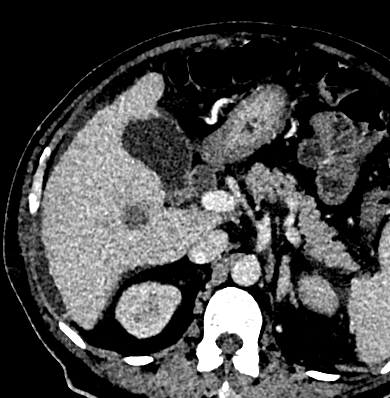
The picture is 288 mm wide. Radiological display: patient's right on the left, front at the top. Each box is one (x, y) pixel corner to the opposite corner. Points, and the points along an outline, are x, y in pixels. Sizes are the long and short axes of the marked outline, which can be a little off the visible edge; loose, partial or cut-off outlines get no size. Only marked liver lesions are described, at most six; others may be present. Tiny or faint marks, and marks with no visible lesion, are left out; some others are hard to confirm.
CT of the upper abdomen, axial slice, liver window.
- Findings: A round hypoattenuating lesion is seen mostly in the right hepatic lobe; it measures about 2.4 x 2.0 cm on this slice.
- Appearance: It measures about 45 HU against about 85 HU in the liver around it.
- Position: (122, 201) to (149, 228).
- Impression: Round hypoattenuating lesion mostly in the right hepatic lobe, up to 2.4 cm here.